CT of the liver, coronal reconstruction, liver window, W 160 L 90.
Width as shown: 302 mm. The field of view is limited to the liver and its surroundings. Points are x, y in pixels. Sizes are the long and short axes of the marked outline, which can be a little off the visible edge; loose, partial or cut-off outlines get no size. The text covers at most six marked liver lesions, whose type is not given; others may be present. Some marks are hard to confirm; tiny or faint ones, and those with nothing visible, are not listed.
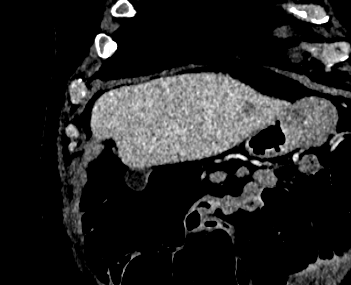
This plane shows a hypoattenuating lesion in the left lobe, about 11 x 10 mm. Its attenuation is about 75 HU; the adjacent liver is about 110 HU. Position: (248, 106).